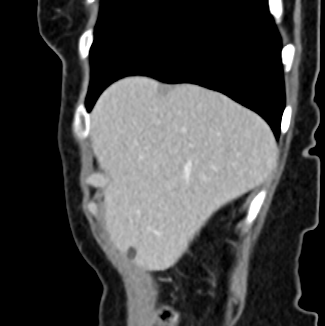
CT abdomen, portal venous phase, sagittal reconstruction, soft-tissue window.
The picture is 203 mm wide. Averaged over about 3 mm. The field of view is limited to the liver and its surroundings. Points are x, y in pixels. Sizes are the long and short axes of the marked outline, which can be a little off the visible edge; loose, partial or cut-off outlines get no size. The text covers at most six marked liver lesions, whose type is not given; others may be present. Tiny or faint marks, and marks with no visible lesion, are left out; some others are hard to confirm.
FINDINGS: This plane shows a hypoattenuating lesion in the right lobe, about 9 by 7 mm. Position: (131, 253).
Impression: Hypoattenuating lesion, 9 mm, in the right lobe.